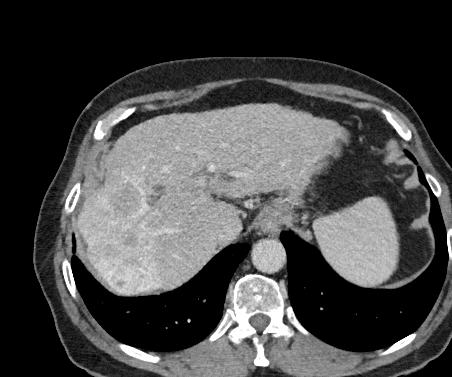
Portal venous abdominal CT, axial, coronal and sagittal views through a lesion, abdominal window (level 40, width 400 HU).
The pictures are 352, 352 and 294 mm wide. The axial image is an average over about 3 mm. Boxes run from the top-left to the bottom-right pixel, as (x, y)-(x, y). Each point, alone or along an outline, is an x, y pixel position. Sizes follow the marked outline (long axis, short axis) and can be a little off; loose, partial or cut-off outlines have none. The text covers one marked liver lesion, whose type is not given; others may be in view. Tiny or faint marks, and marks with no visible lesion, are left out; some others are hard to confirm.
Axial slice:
A round hypoattenuating lesion is seen in the right lobe, posteriorly; it measures about 1.2 x 1.1 cm on this slice. Its attenuation is about 85 HU; the adjacent liver is about 125 HU. Its outline runs through (126, 232) (133, 232) (136, 235) (137, 239) (133, 245) (128, 245) (124, 242) (123, 237).
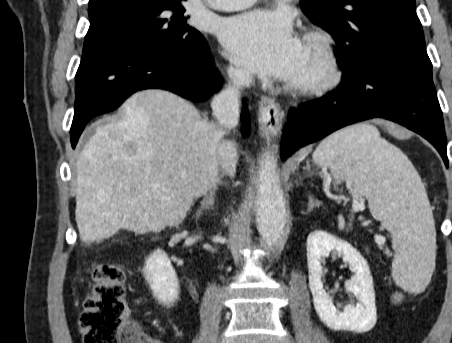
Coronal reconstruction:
1.2 x 1.1 cm. Outline: (128, 141) (134, 142) (136, 145) (136, 152) (133, 154) (125, 152) (123, 148) (124, 144).
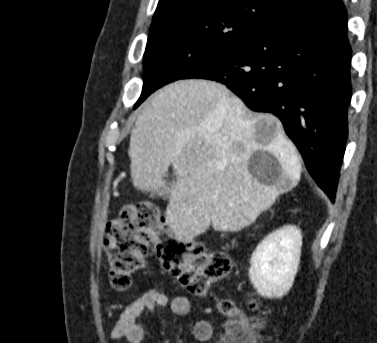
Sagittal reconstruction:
1.1 x 1.0 cm. Outline: (236, 141) (242, 142) (245, 148) (244, 152) (238, 154) (233, 152) (232, 145).
IMPRESSION: The lesion is 1.2 x 1.1 x 1.1 cm in extent (transverse x anteroposterior x craniocaudal), about 0.69 mL.